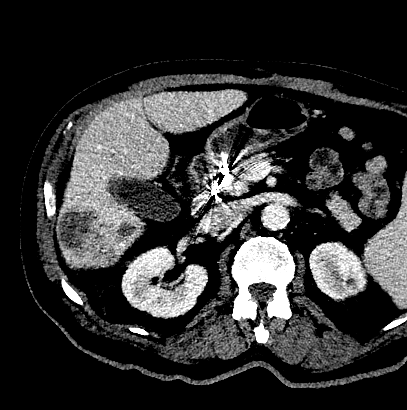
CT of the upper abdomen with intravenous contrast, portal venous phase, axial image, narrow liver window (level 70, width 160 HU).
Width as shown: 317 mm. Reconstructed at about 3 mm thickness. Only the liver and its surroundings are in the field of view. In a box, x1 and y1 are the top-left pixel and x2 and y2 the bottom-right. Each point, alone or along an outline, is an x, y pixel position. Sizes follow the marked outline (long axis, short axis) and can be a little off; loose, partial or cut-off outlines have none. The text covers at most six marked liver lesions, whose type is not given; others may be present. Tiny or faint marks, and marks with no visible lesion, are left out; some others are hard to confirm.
Findings: One marked liver lesion appears as at least three separate parts on this slice. (1a) Hypoattenuating, poorly enhancing part in the right liver lobe, at (75, 228). This slice passes near its lower end. (1b) Hypoattenuating, poorly enhancing part, in the right lobe, at (125, 231). It is larger on the slices above. (1c) Hypoattenuating part, in the right hepatic lobe, at (110, 254). It is larger on the slices above. Part 1a's attenuation is about 40 HU; the adjacent liver is about 95 HU.